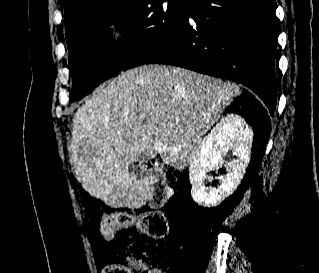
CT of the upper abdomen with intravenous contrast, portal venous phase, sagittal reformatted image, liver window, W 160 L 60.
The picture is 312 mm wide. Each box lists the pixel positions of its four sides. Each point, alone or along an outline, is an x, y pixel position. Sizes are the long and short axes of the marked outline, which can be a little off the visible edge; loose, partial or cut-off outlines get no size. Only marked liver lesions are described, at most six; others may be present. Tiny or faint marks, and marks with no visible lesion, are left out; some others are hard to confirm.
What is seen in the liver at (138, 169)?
Lobulated hypoattenuating, poorly enhancing lesion mostly in the right hepatic lobe. It is hypoattenuating to the liver parenchyma by about 35 HU (45 versus 80 HU). It may consist of adjoining lesions.
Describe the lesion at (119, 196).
Mildly hypoattenuating lesion in the liver, subcapsular. It measures about 70 HU against about 80 HU in the liver around it.
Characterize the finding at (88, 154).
Ovoid hypoattenuating lesion in the liver. Only its margin lies in this plane. It measures about 65 HU against about 85 HU in the liver around it.